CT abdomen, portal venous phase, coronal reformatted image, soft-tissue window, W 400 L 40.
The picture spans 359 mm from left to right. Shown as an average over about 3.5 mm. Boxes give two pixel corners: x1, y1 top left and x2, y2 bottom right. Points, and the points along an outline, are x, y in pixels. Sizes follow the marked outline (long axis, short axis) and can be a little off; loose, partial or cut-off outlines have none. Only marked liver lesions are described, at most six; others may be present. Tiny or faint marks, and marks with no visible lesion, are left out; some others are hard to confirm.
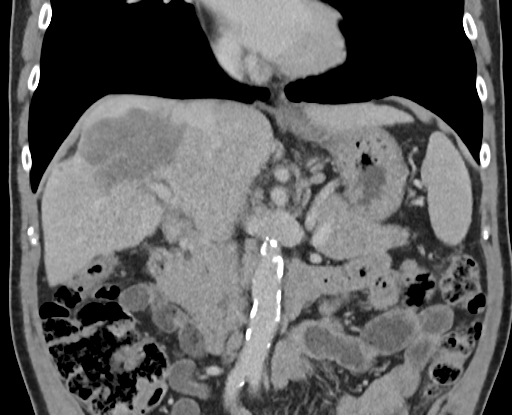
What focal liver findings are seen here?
A hypoattenuating, poorly enhancing lesion is seen in the right hepatic lobe; it measures about 7.3 x 4.7 cm on this plane.
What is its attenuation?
It is hypoattenuating to the liver parenchyma by about 45 HU (50 versus 95 HU).
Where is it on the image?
Its outline runs through 139,110 167,117 172,123 181,127 182,137 175,150 173,159 170,163 158,167 145,179 123,180 114,184 109,189 105,189 97,174 97,168 88,163 82,156 84,134 98,121 106,120 107,118 123,118.